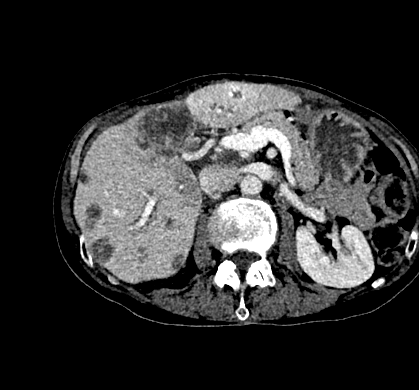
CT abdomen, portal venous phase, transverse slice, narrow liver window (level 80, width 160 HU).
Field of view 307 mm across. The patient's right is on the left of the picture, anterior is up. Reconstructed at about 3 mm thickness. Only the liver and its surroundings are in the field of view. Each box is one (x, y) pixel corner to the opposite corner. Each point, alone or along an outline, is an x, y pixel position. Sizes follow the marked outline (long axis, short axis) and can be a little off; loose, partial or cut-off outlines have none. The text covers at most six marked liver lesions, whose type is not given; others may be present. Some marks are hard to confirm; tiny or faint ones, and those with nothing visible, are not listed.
{"findings": "There are at least seven marked areas on this slice; they are parts of at least six liver lesions. (1) Poorly enhancing, hypoattenuating lesion, 46 x 36 mm, in the liver, outline 175,104 182,104 186,106 193,118 194,128 188,137 171,152 168,153 155,151 150,148 140,147 135,139 136,124 139,116 143,112 149,111 151,109. (2a) Rounded poorly enhancing, hypoattenuating part, 19 x 18 mm, in the right lobe, toward the back, outline 101,237 106,237 113,247 113,251 110,257 105,261 97,261 95,258 92,258 89,251 90,245 96,239. (2b) 20 x 12 mm hypoattenuating, poorly enhancing part in the right liver lobe, outline 91,205 97,205 101,210 101,214 94,228 89,230 85,227 84,221 86,217 86,210. (3) 11 x 8 mm ovoid poorly enhancing, hypoattenuating lesion in the right lobe, posteriorly, abutting the liver capsule, outline 177,255 182,255 183,263 179,267 174,267 173,260 174,257. (4) 7 mm hypoattenuating lesion in the right lobe, outline 81,174 85,174 87,176 88,179 86,182 82,182 80,180. (5) Hypoattenuating lesion, 6 mm, in the right liver lobe, outline 169,218 173,221 171,226 166,225 166,220. At this size, lesions 4 and 5 are too small to characterize.", "appearance": "Lesion 1's attenuation is about 50 HU; the adjacent liver is about 90 HU.", "impression": "Multiple liver lesions in both lobes, up to 4.6 cm here. All are hypoattenuating to the liver."}